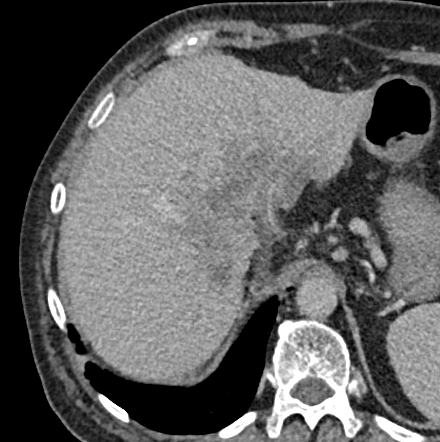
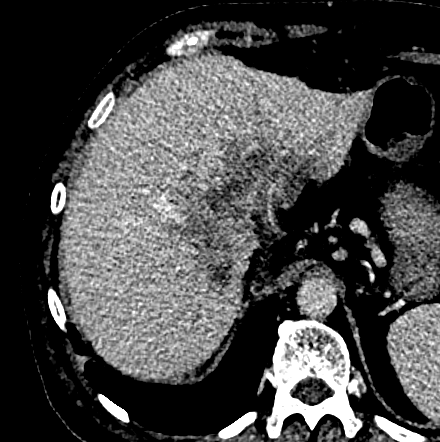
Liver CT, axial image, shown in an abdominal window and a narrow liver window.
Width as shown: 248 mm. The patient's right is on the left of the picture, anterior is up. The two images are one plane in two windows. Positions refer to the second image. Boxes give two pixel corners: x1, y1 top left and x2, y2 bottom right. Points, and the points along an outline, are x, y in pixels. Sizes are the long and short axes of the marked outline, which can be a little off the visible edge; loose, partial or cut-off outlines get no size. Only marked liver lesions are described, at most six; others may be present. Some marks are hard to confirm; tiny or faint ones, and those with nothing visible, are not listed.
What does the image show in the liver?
Large lobulated hypoattenuating lesion in the liver.
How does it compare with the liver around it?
It is hypoattenuating to the liver parenchyma by about 30 HU (65 versus 95 HU). It is heterogeneous, ranging from about 30 to 100 HU. It may consist of adjoining lesions.
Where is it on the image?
Position: (253, 179).